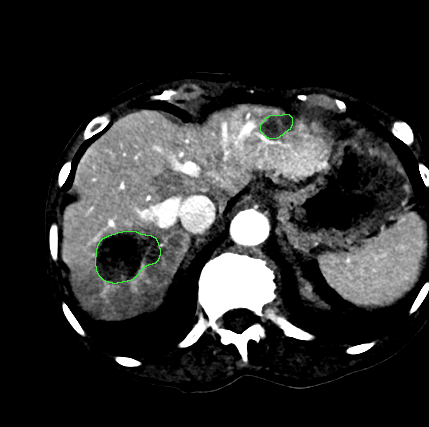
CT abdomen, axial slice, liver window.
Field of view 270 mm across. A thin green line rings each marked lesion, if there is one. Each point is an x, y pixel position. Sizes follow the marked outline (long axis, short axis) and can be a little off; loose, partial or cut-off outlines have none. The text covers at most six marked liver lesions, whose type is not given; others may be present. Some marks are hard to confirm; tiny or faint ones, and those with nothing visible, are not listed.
This slice shows two marked liver lesions. (1) 4.2 x 3.1 cm oval hypoattenuating mass lesion in the right hepatic lobe, at (120, 257). (2) Ovoid hypoattenuating lesion, 2.1 x 1.4 cm, in the left hepatic lobe, at (274, 126). Lesion 1's attenuation is about 45 HU; the adjacent liver is about 120 HU.